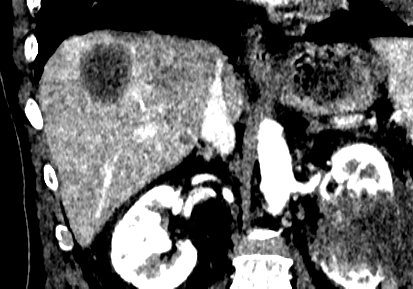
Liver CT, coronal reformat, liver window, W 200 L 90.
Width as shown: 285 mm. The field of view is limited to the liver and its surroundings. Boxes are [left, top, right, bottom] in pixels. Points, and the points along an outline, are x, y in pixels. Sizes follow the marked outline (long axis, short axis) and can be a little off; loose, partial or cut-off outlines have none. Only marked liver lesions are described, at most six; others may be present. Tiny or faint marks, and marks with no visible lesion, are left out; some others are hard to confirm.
{"findings": "This plane shows three marked liver lesions. (1) Rounded hypoattenuating mass, 4.2 x 3.5 cm, in the right hepatic lobe, outline 97,44 119,45 124,49 129,57 130,64 128,82 122,95 116,102 103,103 95,101 88,93 83,82 81,74 82,58 92,46. (2) Hypoattenuating focal lesion, in the right hepatic lobe, at (163, 78). This plane passes near its edge. (3) 0.8 cm hypoattenuating focal lesion in the right hepatic lobe, within [180, 135, 190, 143]. At this size, lesion 3 is too small to characterize.", "appearance": "Lesion 1 measures about 40 HU against about 120 HU in the liver around it. It is heterogeneous, ranging from about 15 to 70 HU.", "impression": "Three liver lesions in the right lobe, the largest 4.2 cm on this plane. All are hypoattenuating to the liver."}